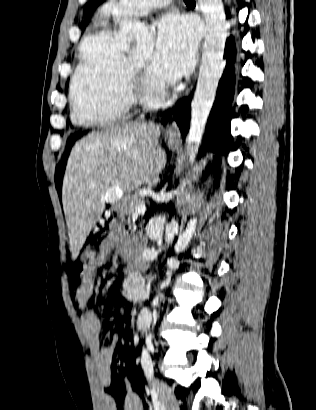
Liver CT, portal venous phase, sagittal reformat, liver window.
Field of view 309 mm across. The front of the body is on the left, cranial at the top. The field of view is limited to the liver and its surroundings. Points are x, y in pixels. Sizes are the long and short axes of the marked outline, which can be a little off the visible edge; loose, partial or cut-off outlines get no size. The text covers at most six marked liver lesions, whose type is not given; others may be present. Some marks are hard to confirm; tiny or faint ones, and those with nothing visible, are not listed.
On this image: Ovoid hyperattenuating lesion in the left liver lobe, about 2.0 x 1.4 cm. Its attenuation is about 115 HU; the adjacent liver is about 80 HU.
Summary: Ovoid hyperattenuating lesion in the left liver lobe, up to 2.0 cm here.